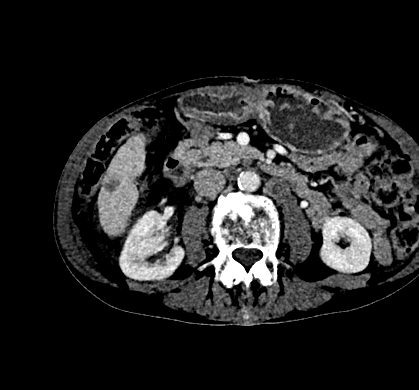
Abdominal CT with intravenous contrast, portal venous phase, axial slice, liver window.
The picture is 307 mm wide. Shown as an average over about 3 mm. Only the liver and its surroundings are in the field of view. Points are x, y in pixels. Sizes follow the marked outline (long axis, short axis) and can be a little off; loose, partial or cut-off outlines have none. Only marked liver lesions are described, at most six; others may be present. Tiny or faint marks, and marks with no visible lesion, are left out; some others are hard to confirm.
This slice shows a poorly enhancing, hypoattenuating lesion in the right hepatic lobe, about 11 x 9 mm. Its attenuation is about 55 HU; the adjacent liver is about 100 HU. Position: (112, 184).